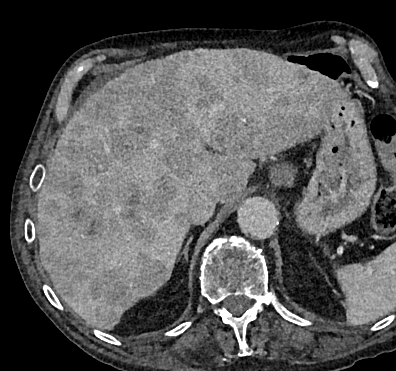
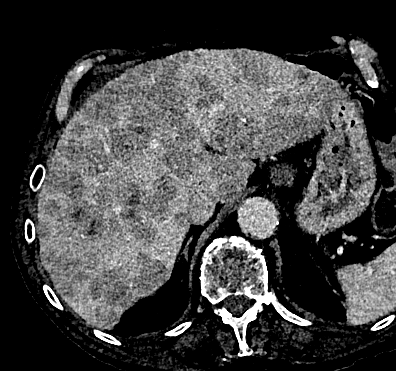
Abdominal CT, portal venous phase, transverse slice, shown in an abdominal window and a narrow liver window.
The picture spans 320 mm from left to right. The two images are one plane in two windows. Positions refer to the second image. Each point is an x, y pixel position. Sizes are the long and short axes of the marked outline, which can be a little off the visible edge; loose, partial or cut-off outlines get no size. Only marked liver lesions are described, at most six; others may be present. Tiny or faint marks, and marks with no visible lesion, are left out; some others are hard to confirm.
FINDINGS: This slice shows 11 marked areas, which belong to two liver lesions. (1a) Large lobulated hypoattenuating part in the liver, at (153, 105). (1b) Large hypoattenuating part mostly in the left hepatic lobe, at (236, 136). (1c) Hypoattenuating part, 105 x 51 mm overall, mainly in the right lobe, at (146, 210). (1d) Large hypoattenuating part in the right liver lobe, abutting the liver capsule, at (115, 287). (1e) Oval hypoattenuating part, 35 x 25 mm, in the left hepatic lobe, at (253, 69). (1f) Hypoattenuating part, 28 x 23 mm, in the left lobe, at (206, 93). Part 1a's attenuation is about 70 HU; the adjacent liver is about 90 HU. Its outline is notched, as when neighboring lesions touch.
Summary: Multiple liver lesions in both lobes. All are hypoattenuating to the liver.